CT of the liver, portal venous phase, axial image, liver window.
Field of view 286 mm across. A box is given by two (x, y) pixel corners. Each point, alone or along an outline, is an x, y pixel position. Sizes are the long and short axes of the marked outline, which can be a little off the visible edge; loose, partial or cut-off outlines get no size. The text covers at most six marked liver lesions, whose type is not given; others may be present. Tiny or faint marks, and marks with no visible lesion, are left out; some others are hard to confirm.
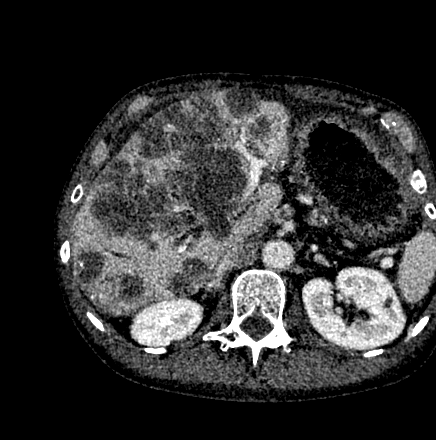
- Findings: This slice shows five marked areas, which belong to two liver lesions. (1a) Hypoattenuating part in the liver, 112 x 86 mm overall, within (90, 98)-(247, 249). (1b) Hypoattenuating, poorly enhancing part, 41 x 22 mm overall, in the left liver lobe, outline (230, 86) (237, 93) (255, 93) (258, 100) (257, 113) (265, 116) (270, 124) (269, 131) (264, 137) (257, 138) (251, 135) (249, 132) (249, 125) (252, 118) (250, 116) (235, 117) (227, 111) (224, 105) (224, 92). (1c) Ovoid hypoattenuating part, 31 x 20 mm, mostly in the right hepatic lobe, outline (190, 258) (199, 258) (205, 261) (211, 270) (211, 278) (206, 284) (196, 288) (190, 293) (184, 296) (176, 296) (168, 288) (169, 278) (173, 273) (180, 271) (183, 263). (2) Poorly enhancing, hypoattenuating focal lesion, 22 x 18 mm, in the right liver lobe, outline (83, 250) (95, 251) (103, 257) (103, 266) (100, 275) (94, 280) (86, 283) (82, 282) (77, 276) (77, 256). (1d) Poorly enhancing, hypoattenuating part, 20 x 18 mm, in the right liver lobe, toward the back, outline (123, 275) (135, 276) (141, 280) (144, 292) (140, 299) (135, 301) (126, 301) (121, 298) (119, 294) (119, 279).
- Appearance: Part 1a's attenuation is about 55 HU; the adjacent liver is about 110 HU. It enhances only in part, measuring from about 30 to 95 HU. It may consist of adjoining lesions.
- Impression: Multiple liver lesions in both lobes, up to 11.2 cm here. All are hypoattenuating to the liver.